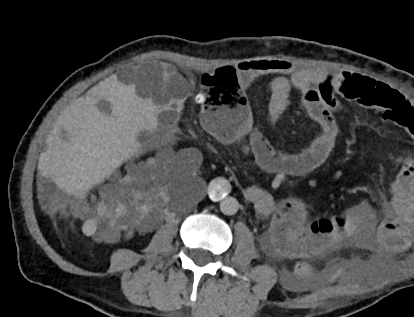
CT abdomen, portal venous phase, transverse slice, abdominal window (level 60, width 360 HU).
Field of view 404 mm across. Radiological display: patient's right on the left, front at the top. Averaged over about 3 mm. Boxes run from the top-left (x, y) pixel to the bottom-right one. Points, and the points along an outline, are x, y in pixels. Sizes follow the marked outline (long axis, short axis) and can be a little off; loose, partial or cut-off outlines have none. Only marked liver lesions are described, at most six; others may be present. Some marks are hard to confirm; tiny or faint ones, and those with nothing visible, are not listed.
There are five marked areas on this slice; they are parts of four liver lesions. (1a) Large hypoattenuating part, mostly in the left hepatic lobe, at (148, 77). It is larger on the slices above. (2) 1.8 x 1.3 cm ovoid hypoattenuating lesion in the right liver lobe, anteriorly, outline 99,99 104,99 110,103 111,107 110,114 106,114 98,109 96,106 96,102. (1b) Hypoattenuating part in the liver, at (143, 136). This slice passes near its lower end. (3) Hypoattenuating lesion, in the right liver lobe, at (47, 186). This slice passes near its lower end. (4) Hypoattenuating lesion in the right liver lobe, at (64, 134). It is larger on the slices below. Part 1a measures about 15 HU against about 80 HU in the liver around it. It could be a cluster of lesions or two adjacent lesions that have merged.